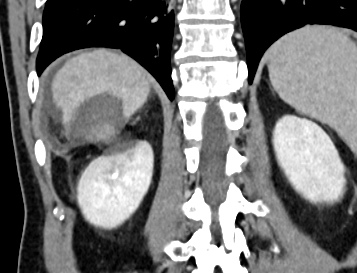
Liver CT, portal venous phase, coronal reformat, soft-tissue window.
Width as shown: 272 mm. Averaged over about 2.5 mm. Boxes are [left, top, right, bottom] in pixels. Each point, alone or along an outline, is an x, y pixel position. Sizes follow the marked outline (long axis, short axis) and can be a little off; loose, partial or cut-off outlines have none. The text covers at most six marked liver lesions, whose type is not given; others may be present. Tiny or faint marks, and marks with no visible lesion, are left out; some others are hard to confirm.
- Findings: Hypoattenuating lesion in the right lobe, subcapsular, about 42 x 35 mm.
- Appearance: It is hypoattenuating to the liver parenchyma by about 80 HU (40 versus 120 HU). It enhances only in part, measuring from about 25 to 85 HU.
- Position: [75, 96, 125, 141].
- Impression: Hypoattenuating lesion in the right lobe, up to 4.2 cm here.